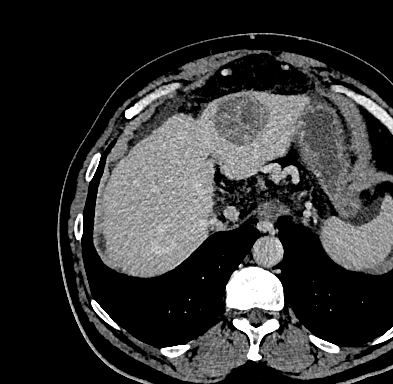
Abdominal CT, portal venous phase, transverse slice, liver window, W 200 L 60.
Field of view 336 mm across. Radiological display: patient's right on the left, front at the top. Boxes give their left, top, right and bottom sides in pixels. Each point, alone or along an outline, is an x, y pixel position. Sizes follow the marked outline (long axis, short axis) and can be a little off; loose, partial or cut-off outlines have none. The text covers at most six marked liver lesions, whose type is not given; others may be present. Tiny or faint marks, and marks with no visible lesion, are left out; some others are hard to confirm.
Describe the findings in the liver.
There is a hypoattenuating, poorly enhancing mass in the left hepatic lobe, measuring about 49 x 43 mm.
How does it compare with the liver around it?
Its attenuation is about 50 HU; the adjacent liver is about 85 HU.
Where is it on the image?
Outline: (241, 94) (247, 95) (263, 104) (268, 110) (268, 118) (267, 122) (255, 138) (250, 142) (239, 145) (234, 144) (219, 135) (212, 121) (212, 117) (220, 101) (227, 97).